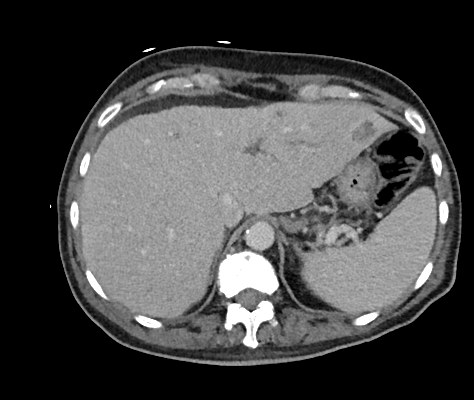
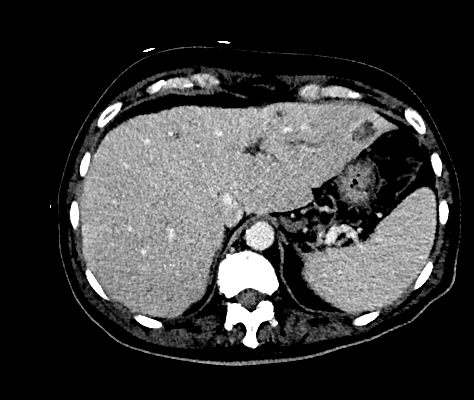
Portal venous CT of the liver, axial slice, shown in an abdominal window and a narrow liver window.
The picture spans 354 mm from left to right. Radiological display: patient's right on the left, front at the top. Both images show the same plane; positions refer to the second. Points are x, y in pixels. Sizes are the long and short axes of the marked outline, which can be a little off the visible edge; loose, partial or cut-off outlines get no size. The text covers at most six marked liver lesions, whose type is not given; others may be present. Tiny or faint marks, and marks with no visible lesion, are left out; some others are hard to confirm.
Findings: This slice shows a hypoattenuating, poorly enhancing focal lesion in the left liver lobe, about 1.9 x 1.6 cm. It is hypoattenuating to the liver parenchyma by about 35 HU (60 versus 95 HU).
Summary: Hypoattenuating, poorly enhancing focal lesion, 1.9 cm, in the left liver lobe.